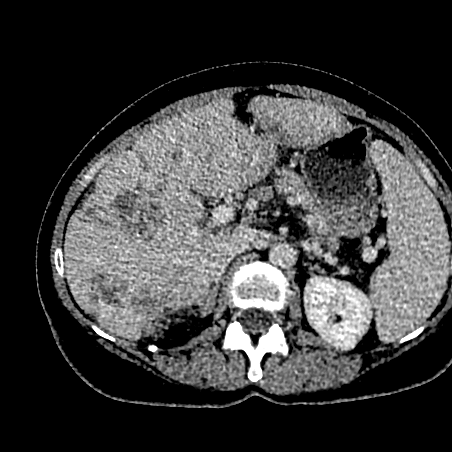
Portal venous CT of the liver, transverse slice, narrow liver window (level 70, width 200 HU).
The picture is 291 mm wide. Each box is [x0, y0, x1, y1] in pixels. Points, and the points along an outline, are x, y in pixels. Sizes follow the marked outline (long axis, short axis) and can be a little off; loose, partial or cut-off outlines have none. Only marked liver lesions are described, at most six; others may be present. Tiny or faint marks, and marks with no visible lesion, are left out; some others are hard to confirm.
- Findings: Four focal liver lesions are marked on this slice. (1) Hypoattenuating mass, 5.3 x 3.1 cm, in the right liver lobe, outline 125,191 134,191 141,199 156,203 163,214 163,226 152,239 146,242 133,240 116,231 104,228 88,219 84,214 85,209 89,206 107,208 116,196. (2) Hypoattenuating lesion in the right lobe, at (153, 309). (3) Hypoattenuating focal lesion in the left liver lobe, at (270, 128). This slice passes near its lower end. (4) 0.6 cm hypoattenuating lesion in the liver, outline 174,150 178,152 178,155 175,158 171,155. At this size, lesion 4 is too small to characterize.
- Appearance: Lesion 1 measures about 65 HU against about 90 HU in the liver around it. It is partially enhancing, ranging from about 30 to 100 HU.
- Impression: Four liver lesions in both lobes on this slice. All are hypoattenuating to the liver.